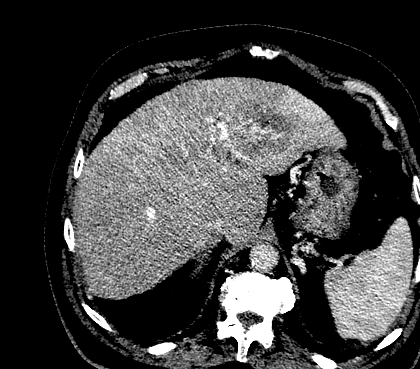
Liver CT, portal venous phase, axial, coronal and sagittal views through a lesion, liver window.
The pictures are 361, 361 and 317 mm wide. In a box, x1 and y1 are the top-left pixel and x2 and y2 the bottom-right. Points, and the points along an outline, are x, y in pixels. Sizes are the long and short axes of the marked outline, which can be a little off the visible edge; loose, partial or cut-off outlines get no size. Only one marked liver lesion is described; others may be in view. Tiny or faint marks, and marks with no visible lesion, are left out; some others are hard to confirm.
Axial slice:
Faintly hypoattenuating lesion in the left lobe. It measures about 75 HU against about 90 HU in the liver around it. It lies at (259, 129).
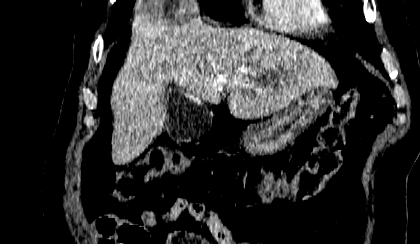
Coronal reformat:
Location on the image: (259, 78).
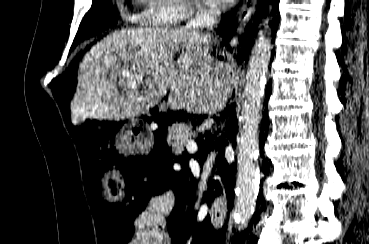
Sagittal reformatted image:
57 by 48 mm. Location on the image: x1=101 y1=49 x2=156 y2=108.
Summary: Faintly hypoattenuating lesion in the left lobe.